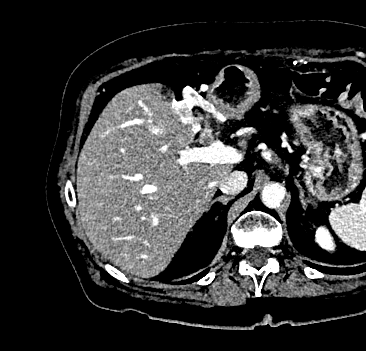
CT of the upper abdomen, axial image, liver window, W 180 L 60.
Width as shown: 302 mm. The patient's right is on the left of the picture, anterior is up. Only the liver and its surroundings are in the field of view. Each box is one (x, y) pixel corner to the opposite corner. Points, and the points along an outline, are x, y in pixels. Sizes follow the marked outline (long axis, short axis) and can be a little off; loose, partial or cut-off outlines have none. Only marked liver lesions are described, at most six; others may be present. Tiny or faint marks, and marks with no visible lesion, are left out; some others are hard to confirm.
- Findings: Hypoattenuating focal lesion in the liver, subcapsular. This slice passes near its upper end.
- Position: (165, 93).
- Impression: Hypoattenuating focal lesion in the liver.